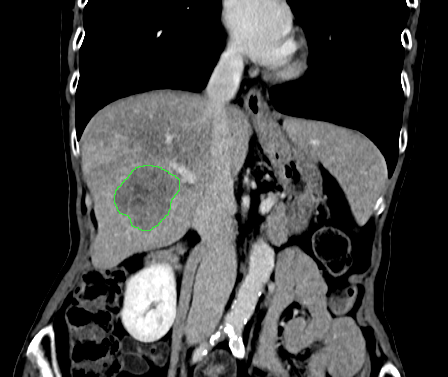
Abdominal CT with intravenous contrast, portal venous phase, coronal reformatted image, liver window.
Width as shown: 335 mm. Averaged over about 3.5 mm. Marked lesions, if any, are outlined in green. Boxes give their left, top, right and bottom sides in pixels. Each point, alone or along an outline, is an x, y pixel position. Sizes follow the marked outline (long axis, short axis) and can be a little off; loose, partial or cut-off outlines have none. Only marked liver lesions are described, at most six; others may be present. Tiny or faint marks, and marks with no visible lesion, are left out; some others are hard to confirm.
Findings: There is a rounded hypoattenuating mass in the right liver lobe, measuring about 50 by 45 mm. Its attenuation is about 70 HU; the adjacent liver is about 90 HU.
Conclusion: Rounded hypoattenuating mass in the right liver lobe, up to 5.0 cm here.